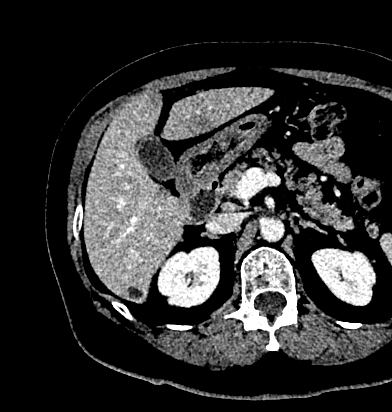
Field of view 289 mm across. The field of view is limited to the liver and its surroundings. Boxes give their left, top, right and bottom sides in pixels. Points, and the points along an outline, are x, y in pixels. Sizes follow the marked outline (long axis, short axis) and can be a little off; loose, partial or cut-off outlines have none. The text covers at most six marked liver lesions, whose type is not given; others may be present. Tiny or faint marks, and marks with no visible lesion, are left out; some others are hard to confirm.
Abdominal CT, portal venous phase, axial image, narrow liver window (level 70, width 180 HU).
Two marked liver lesions are seen on this slice. (1) Hypoattenuating lesion, in the liver, at (201, 123). (2) 1.2 x 0.9 cm hypoattenuating focal lesion in the right lobe, posteriorly, within left=128, top=287, right=142, bottom=299. Lesion 1's attenuation is about 55 HU; the adjacent liver is about 80 HU.